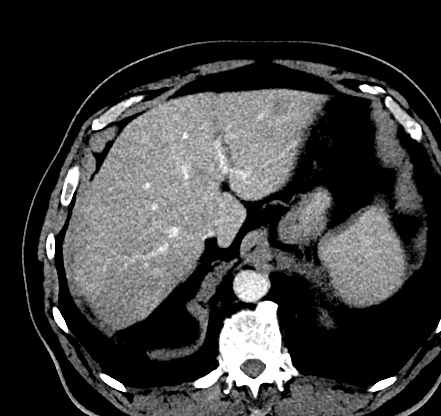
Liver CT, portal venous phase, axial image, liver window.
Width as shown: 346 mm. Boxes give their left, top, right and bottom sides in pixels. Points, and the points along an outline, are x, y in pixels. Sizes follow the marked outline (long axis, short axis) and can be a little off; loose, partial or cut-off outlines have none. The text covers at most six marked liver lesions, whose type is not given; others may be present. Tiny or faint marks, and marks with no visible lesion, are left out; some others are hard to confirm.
Findings: This slice shows two marked liver lesions. (1) Slightly hypoattenuating focal lesion mostly in the left hepatic lobe, at (201, 174). (2) 12 x 9 mm ovoid hypoattenuating lesion in the left lobe, within left=273, top=104, right=287, bottom=114. Lesion 1's attenuation is about 75 HU; the adjacent liver is about 90 HU.
Summary: Multiple liver lesions in the left lobe.